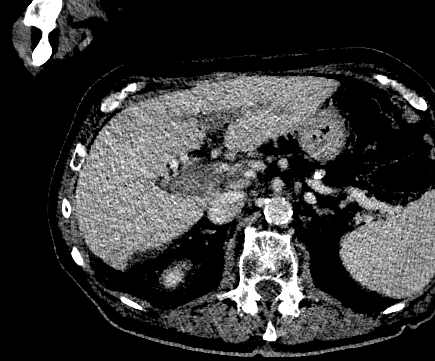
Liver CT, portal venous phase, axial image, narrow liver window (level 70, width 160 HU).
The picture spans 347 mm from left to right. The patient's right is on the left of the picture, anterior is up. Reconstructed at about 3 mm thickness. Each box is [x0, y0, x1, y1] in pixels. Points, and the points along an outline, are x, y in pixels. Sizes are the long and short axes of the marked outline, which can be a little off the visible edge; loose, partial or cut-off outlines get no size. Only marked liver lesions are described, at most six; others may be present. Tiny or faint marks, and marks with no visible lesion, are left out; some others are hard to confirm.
This slice shows a hypoattenuating lesion in the liver. It measures about 50 HU against about 80 HU in the liver around it. Location on the image: (198, 178).